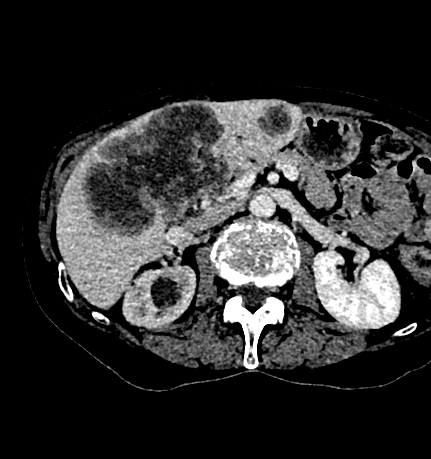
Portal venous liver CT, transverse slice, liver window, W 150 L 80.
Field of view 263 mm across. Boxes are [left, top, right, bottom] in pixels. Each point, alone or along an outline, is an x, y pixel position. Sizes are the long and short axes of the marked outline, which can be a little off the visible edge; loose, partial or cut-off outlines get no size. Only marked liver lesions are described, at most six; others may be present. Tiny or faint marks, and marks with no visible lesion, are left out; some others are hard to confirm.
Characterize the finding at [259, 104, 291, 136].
Round hypoattenuating, poorly enhancing lesion in the left liver lobe, about 21 by 20 mm. Its attenuation is about 45 HU; the adjacent liver is about 100 HU.
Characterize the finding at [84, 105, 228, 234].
Hypoattenuating mass mainly in the right lobe, about 97 by 70 mm. It measures about 35 HU against about 100 HU in the liver around it. It is partially enhancing, ranging from about 15 to 70 HU.